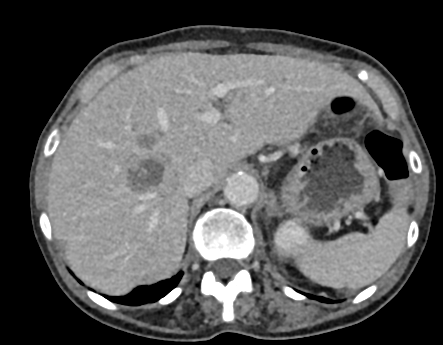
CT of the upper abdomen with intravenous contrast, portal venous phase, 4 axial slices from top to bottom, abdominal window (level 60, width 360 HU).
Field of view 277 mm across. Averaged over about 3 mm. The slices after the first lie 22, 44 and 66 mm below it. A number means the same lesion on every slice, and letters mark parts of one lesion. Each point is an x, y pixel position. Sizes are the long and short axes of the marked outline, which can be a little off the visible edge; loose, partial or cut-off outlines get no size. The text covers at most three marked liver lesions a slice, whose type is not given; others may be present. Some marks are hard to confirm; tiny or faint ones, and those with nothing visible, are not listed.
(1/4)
One marked liver lesion appears as two separate parts on this slice. (1a) 2.9 x 2.1 cm hypoattenuating part mainly in the right lobe, at (145, 174). (1b) Poorly enhancing, hypoattenuating part, 1.3 x 1.0 cm, in the liver, at (145, 141). Part 1a's attenuation is about 40 HU; the adjacent liver is about 100 HU. It enhances only in part, measuring from about 20 to 75 HU.
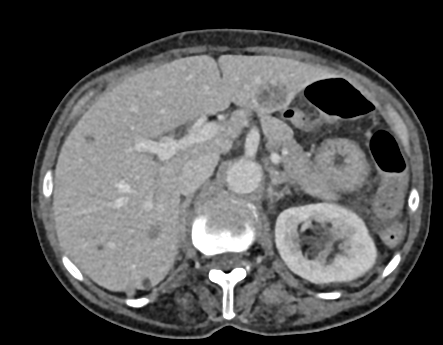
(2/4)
Five marked liver lesions are seen on this slice. (2) 2.0 x 1.6 cm poorly enhancing, hypoattenuating lesion in the left lobe, at (270, 95). (3) 0.9 cm hypoattenuating lesion in the right hepatic lobe, posteriorly, at (154, 231). (4) Hypoattenuating focal lesion, 0.6 cm, in the right lobe, at (89, 138). At this size, lesion 4 is too small to characterize. Lesion 2's attenuation is about 60 HU; the adjacent liver is about 105 HU.
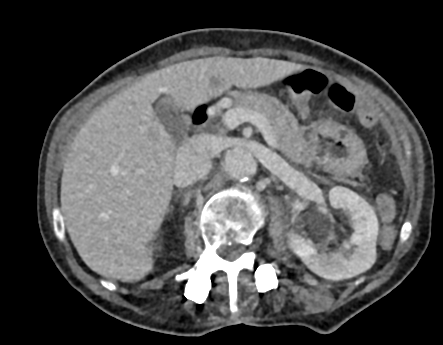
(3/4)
(5) This slice shows a hypoattenuating focal lesion in the left lobe, about 0.9 cm. Location on the image: (216, 83).
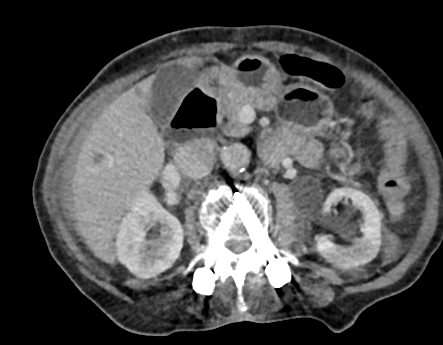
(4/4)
Two focal liver lesions are marked on this slice. (6) Hypoattenuating lesion, 0.8 cm, in the right hepatic lobe, at (97, 158). (7) 0.8 cm hypoattenuating lesion in the liver, at (138, 92). Lesion 7 is too small to characterize.
Summary: The scan holds more than 15 marked liver lesions in both lobes.